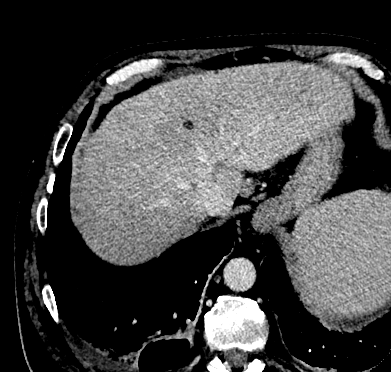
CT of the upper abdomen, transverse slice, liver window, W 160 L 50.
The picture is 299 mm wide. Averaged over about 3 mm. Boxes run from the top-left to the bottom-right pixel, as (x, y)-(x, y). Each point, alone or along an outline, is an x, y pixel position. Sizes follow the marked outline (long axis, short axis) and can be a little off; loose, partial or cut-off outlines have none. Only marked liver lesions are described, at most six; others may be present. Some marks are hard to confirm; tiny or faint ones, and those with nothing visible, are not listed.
Description: Hypoattenuating lesion in the left lobe, about 0.8 cm. At this size it is too small to characterize. Location on the image: (184, 120)-(192, 129).
IMPRESSION: Hypoattenuating lesion in the left lobe, up to 8 mm here.